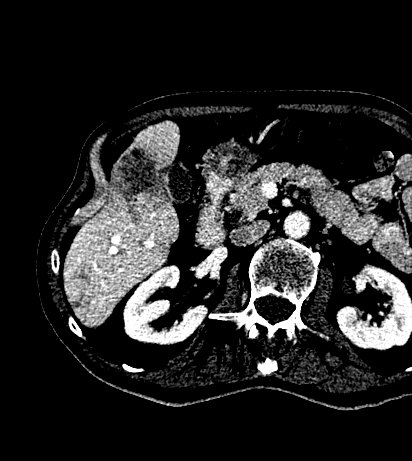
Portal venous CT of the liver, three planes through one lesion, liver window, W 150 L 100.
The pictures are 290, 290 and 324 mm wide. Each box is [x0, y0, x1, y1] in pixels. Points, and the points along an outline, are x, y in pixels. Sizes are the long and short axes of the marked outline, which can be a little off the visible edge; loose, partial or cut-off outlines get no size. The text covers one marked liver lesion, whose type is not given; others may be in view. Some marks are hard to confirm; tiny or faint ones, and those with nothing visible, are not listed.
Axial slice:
A hypoattenuating mass is seen in the right liver lobe. It is hypoattenuating to the liver parenchyma by about 50 HU (65 versus 115 HU). It is partially enhancing, ranging from about 35 to 120 HU. Location on the image: (136, 179).
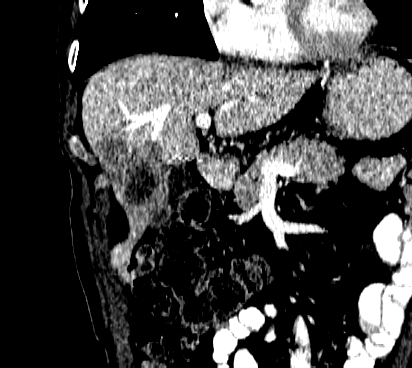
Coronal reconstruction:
57 x 38 mm. Its edge follows 105,135 117,135 118,138 125,140 125,142 131,147 156,145 160,150 160,168 163,174 163,178 157,190 155,191 151,202 148,202 147,205 126,205 125,202 122,202 118,195 116,181 103,161 101,140 105,137.
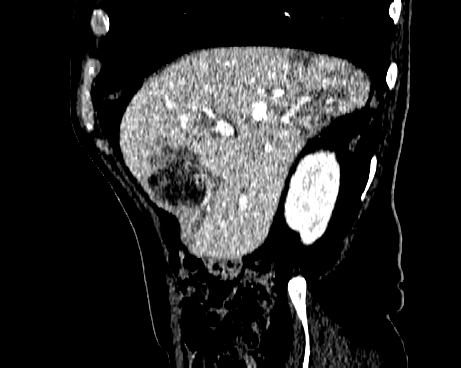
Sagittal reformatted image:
52 x 43 mm. Its edge follows 163,143 170,143 177,147 189,147 199,157 208,171 218,179 218,183 204,205 200,207 175,205 173,207 172,205 161,205 160,202 155,200 149,188 149,179 154,171 154,167 149,160 153,152 158,150.
IMPRESSION: Hypoattenuating mass in the right liver lobe.